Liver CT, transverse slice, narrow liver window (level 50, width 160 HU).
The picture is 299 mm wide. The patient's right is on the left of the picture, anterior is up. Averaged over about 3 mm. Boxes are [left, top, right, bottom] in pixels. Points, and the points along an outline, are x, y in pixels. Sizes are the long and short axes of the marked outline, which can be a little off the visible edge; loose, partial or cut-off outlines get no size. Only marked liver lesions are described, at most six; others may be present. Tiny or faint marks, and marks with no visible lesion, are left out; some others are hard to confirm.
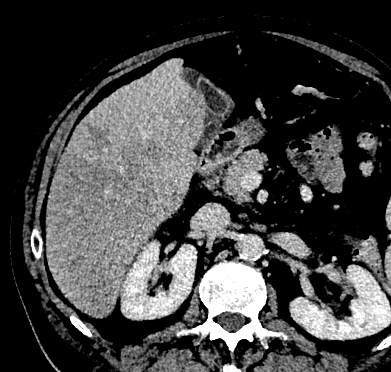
Two marked liver lesions are seen on this slice. (1) Faintly hypoattenuating focal lesion, 2.3 x 1.8 cm, in the right lobe, outline 88,124 96,125 107,131 109,144 106,147 101,150 97,150 89,145 86,135 86,126. (2) Faintly hypoattenuating lesion, in the liver, at (151, 150). Lesion 1's attenuation is about 50 HU; the adjacent liver is about 65 HU.